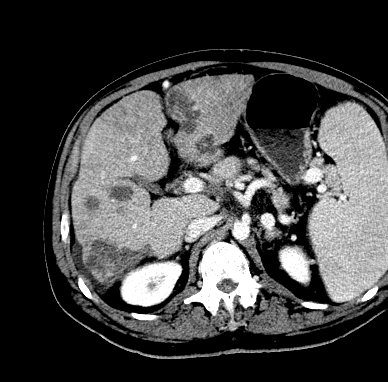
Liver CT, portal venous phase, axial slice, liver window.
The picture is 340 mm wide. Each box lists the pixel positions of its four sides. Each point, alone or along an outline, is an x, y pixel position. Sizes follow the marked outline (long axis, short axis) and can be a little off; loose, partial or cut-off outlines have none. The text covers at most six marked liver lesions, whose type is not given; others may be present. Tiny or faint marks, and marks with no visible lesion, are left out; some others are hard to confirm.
- Findings: There are at least five marked areas on this slice; they are parts of at least two liver lesions. (1a) Large hypoattenuating, poorly enhancing part in the right hepatic lobe, at (104, 260). This slice passes near its lower end. (1b) Poorly enhancing, hypoattenuating part mainly in the left lobe, at (180, 106). It is larger on the slices above. (1c) Oval poorly enhancing, hypoattenuating part, in the right hepatic lobe, at (121, 193). It is larger on the slices above. (2) Round hypoattenuating, poorly enhancing focal lesion, 19 x 18 mm, in the left liver lobe, within left=196, top=135, right=217, bottom=154. (1d) Rounded hypoattenuating, poorly enhancing part in the right lobe, at (91, 203). It is larger on the slices above.
- Appearance: Part 1a's attenuation is about 45 HU; the adjacent liver is about 85 HU.
- Impression: Multiple liver lesions in both lobes. All are hypoattenuating to the liver.